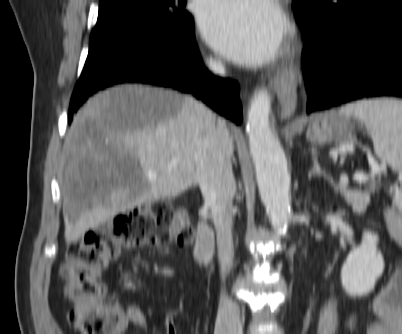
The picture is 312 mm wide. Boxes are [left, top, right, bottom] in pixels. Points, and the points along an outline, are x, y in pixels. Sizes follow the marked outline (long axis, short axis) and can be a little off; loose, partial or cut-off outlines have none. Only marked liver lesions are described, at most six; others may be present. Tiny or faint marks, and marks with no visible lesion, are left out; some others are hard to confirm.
Abdominal CT with intravenous contrast, portal venous phase, coronal reconstruction, soft-tissue window.
Findings: Large hypoattenuating mass in the right lobe, subcapsular. It is hypoattenuating to the liver parenchyma by about 60 HU (30 versus 90 HU). Its outline is notched, as when neighboring lesions touch. It lies at (99, 171).
Conclusion: Large hypoattenuating mass in the right lobe.